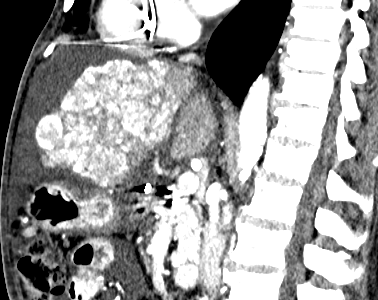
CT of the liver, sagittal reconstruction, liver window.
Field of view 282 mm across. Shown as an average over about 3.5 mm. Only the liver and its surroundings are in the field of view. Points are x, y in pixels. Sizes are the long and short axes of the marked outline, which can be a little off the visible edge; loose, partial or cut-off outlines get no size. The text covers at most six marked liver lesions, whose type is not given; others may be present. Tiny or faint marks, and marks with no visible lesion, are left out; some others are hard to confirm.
{"findings": "Large hyperattenuating lesion in the left hepatic lobe.", "appearance": "Its attenuation is about 90 HU; the adjacent liver is about 25 HU. It is heterogeneous.", "position": "It lies at (113, 120).", "impression": "Large hyperattenuating lesion in the left hepatic lobe on this plane."}